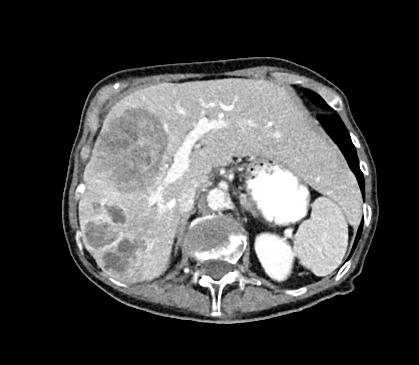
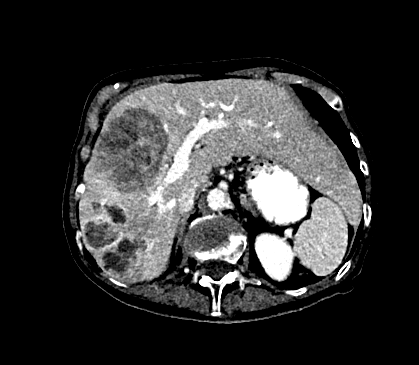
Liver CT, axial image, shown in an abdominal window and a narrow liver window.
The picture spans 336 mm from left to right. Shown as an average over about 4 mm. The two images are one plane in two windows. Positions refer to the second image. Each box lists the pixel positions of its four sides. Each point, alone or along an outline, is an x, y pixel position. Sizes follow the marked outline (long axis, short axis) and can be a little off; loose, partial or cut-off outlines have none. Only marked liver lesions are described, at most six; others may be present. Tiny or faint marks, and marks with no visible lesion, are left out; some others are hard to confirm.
Two marked liver lesions are seen on this slice. (1) Oval hypoattenuating lesion, 69 x 52 mm, mostly in the right hepatic lobe, within left=97, top=108, right=166, bottom=191. (2) Large hypoattenuating mass lesion in the right liver lobe, at (120, 257). Lesion 1 measures about 85 HU against about 140 HU in the liver around it. Its margin is well defined.